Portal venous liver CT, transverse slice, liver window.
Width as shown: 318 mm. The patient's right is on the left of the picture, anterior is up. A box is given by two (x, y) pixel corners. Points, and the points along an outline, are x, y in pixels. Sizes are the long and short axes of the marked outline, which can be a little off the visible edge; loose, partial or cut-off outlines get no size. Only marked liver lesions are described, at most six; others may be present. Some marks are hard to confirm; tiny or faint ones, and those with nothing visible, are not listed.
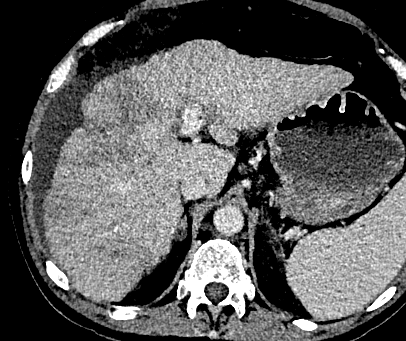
- Findings: At least two marked liver lesions are seen on this slice. (1) Large faintly hypoattenuating lesion, in the liver, at (122, 107). (2) Hypoattenuating lesion, in the left liver lobe, at (213, 116).
- Appearance: Lesion 1 measures about 55 HU against about 70 HU in the liver around it. Its outline is notched, as when neighboring lesions touch.
- Impression: Multiple liver lesions.